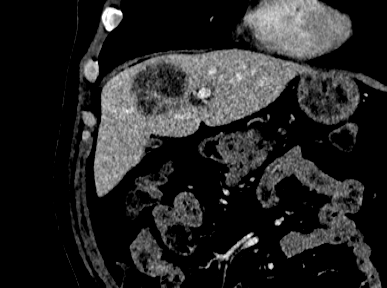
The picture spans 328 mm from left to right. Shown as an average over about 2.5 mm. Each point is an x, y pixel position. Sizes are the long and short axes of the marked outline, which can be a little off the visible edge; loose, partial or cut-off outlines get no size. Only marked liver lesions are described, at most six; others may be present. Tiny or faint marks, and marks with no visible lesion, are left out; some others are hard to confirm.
Liver CT with intravenous contrast, portal venous phase, coronal reformat, liver window, W 180 L 100.
FINDINGS: Hypoattenuating lesion in the liver, about 52 x 44 mm. It is hypoattenuating to the liver parenchyma by about 60 HU (50 versus 110 HU). It enhances only in part, measuring from about 25 to 85 HU.
Summary: Hypoattenuating lesion in the liver, up to 5.2 cm here.